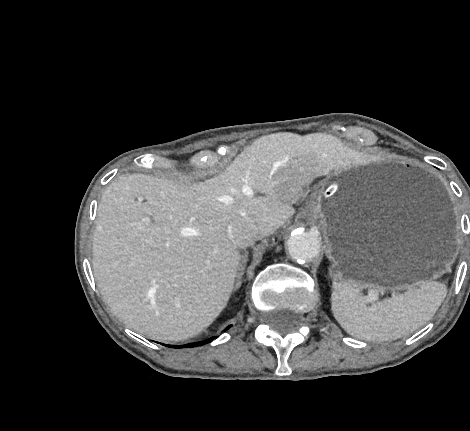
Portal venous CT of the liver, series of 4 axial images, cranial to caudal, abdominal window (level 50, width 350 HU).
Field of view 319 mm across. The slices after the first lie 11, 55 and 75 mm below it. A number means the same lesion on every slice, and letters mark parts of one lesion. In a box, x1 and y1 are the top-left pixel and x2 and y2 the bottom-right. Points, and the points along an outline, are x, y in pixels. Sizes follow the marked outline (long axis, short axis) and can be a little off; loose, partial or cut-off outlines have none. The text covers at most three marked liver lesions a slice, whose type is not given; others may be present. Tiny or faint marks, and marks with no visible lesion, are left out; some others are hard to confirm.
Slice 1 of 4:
(1) This slice shows an oval hypoattenuating mass mainly in the left lobe, about 39 by 24 mm. Its attenuation is about 90 HU; the adjacent liver is about 115 HU. Position: x1=273 y1=155 x2=314 y2=204.
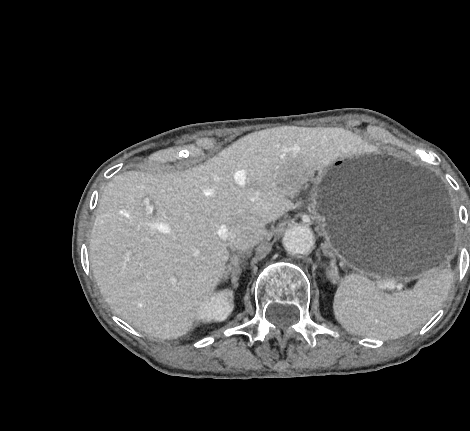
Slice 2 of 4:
(1) Hypoattenuating lesion in the liver, about 28 by 22 mm. Its attenuation is about 85 HU; the adjacent liver is about 110 HU. Location on the image: x1=276 y1=157 x2=312 y2=194.
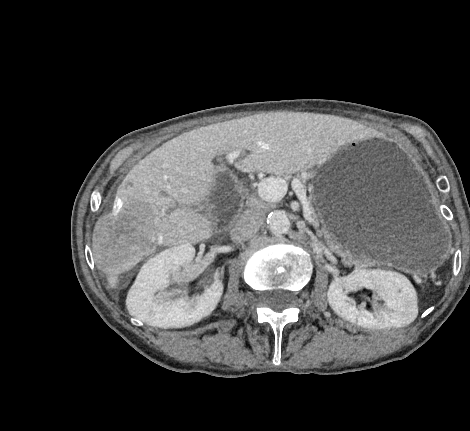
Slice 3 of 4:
(2) An ovoid hypoattenuating mass is seen in the right liver lobe; it measures about 50 by 36 mm on this slice. It is hypoattenuating to the liver parenchyma by about 30 HU (80 versus 110 HU). Position: x1=95 y1=198 x2=156 y2=262.
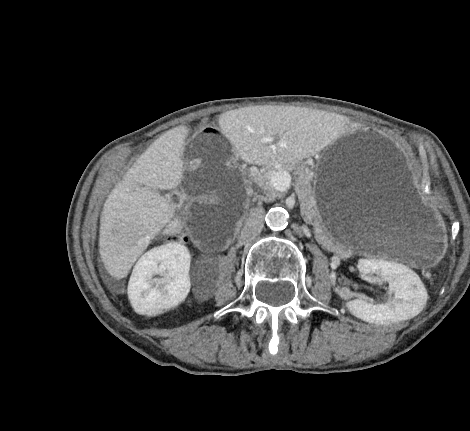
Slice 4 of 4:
(2) This slice shows a mildly hypoattenuating focal lesion in the right liver lobe. It is larger on the slices above. It measures about 95 HU against about 110 HU in the liver around it. Position: (126, 233).
Conclusion: Two liver lesions are marked in the scan.